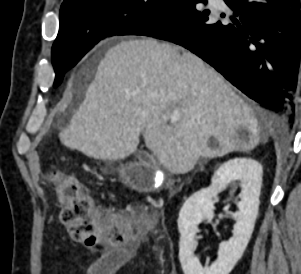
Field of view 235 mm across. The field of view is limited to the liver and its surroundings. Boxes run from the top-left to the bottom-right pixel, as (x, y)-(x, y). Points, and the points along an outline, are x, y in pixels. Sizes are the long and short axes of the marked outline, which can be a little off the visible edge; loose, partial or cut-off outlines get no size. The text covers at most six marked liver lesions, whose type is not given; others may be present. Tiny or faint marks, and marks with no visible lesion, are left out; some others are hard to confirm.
Portal venous abdominal CT, sagittal reformat, abdominal window (level 60, width 360 HU).
Three marked liver lesions are seen on this plane. (1) Ovoid hypoattenuating, poorly enhancing focal lesion, 21 x 14 mm, in the right hepatic lobe, posteriorly, within (235, 124)-(251, 149). (2) Hypoattenuating focal lesion, 12 x 9 mm, in the right lobe, posteriorly, within (208, 136)-(219, 149). (3) 5 mm hypoattenuating focal lesion in the right hepatic lobe, abutting the liver capsule, within (178, 49)-(183, 54). At this size, lesion 3 is too small to characterize. Lesion 1 measures about 35 HU against about 95 HU in the liver around it.